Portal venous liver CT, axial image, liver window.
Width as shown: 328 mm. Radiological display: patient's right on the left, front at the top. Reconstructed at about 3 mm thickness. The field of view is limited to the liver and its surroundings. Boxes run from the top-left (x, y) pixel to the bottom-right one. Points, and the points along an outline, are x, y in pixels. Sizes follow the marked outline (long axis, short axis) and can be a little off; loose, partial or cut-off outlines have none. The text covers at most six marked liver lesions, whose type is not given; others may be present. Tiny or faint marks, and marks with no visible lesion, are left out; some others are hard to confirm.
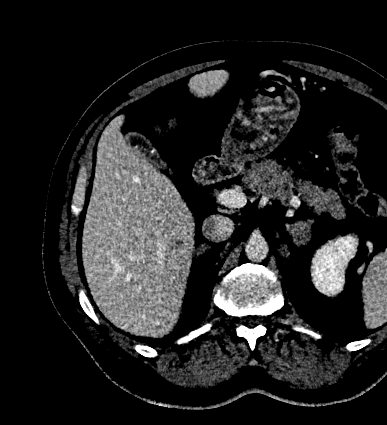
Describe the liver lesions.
Hypoattenuating focal lesion in the right liver lobe, about 8 mm.
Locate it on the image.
Position: (174, 240) to (182, 247).